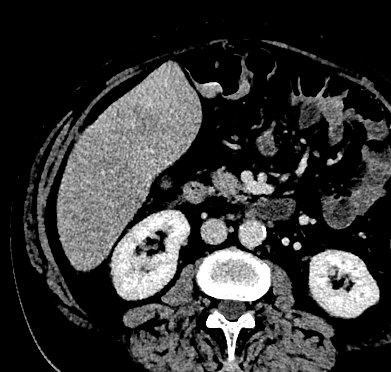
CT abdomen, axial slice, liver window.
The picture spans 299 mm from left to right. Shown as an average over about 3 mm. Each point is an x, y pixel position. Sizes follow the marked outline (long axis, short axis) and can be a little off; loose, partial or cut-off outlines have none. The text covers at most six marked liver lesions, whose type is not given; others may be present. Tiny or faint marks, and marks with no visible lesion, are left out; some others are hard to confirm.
- Findings: Oval faintly hypoattenuating lesion in the liver. This slice passes near its upper end.
- Appearance: Its attenuation is about 55 HU; the adjacent liver is about 70 HU.
- Position: It lies at (145, 119).
- Impression: Oval faintly hypoattenuating lesion in the liver.